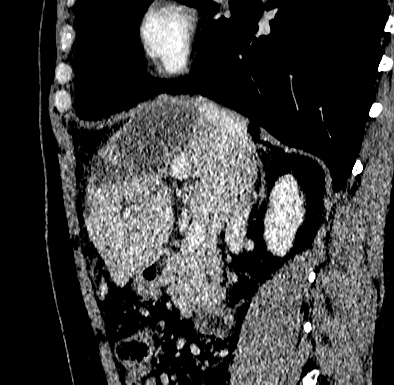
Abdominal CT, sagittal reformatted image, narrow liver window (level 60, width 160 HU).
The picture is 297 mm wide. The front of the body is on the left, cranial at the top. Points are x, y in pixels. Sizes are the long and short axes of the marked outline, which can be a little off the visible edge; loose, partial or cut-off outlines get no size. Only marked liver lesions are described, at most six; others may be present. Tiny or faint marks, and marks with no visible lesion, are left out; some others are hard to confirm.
A hypoattenuating mass is seen in the liver; it measures about 99 x 45 mm on this plane. Its attenuation is about 40 HU; the adjacent liver is about 75 HU.